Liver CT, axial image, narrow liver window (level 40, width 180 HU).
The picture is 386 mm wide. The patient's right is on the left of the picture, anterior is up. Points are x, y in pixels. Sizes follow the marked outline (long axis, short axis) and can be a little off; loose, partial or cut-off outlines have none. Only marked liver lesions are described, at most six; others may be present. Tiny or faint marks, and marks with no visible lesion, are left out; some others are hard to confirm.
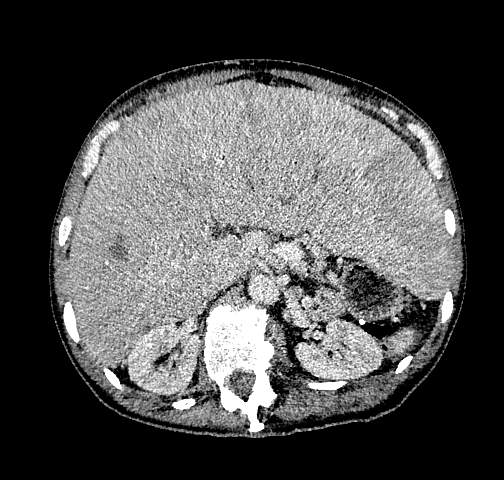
On this image: At least four marked liver lesions are seen on this slice. (1) Faintly hypoattenuating lesion in the left lobe, at (375, 171). (2) Lobulated mildly hypoattenuating lesion in the left hepatic lobe, at (254, 114). (3) Mildly hypoattenuating lesion, in the left lobe, at (300, 121). (4) Oval hypoattenuating lesion, 20 x 15 mm, in the right lobe, at (118, 249). Lesion 1's attenuation is about 60 HU; the adjacent liver is about 70 HU. It could be a cluster of lesions or two adjacent lesions that have merged.
IMPRESSION: Multiple liver lesions in both lobes. All are hypoattenuating to the liver.